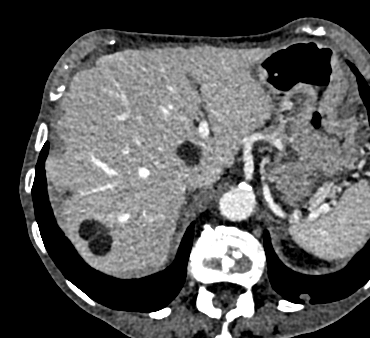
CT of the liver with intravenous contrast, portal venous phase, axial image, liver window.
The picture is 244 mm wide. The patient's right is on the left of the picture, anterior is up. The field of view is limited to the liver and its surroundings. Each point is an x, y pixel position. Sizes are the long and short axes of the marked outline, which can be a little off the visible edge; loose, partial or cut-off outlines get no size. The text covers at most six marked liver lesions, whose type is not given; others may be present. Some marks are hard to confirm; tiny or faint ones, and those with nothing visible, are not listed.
Three focal liver lesions are marked on this slice. (1) 26 x 17 mm hypoattenuating lesion in the right hepatic lobe, toward the back, at (98, 237). (2) 17 x 14 mm hypoattenuating lesion in the liver, at (190, 153). (3) 9 x 7 mm hypoattenuating lesion in the right lobe, at (66, 193). Lesion 1 is hypoattenuating to the liver parenchyma by about 90 HU (30 versus 120 HU). It is well defined.